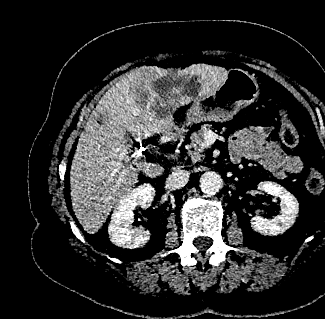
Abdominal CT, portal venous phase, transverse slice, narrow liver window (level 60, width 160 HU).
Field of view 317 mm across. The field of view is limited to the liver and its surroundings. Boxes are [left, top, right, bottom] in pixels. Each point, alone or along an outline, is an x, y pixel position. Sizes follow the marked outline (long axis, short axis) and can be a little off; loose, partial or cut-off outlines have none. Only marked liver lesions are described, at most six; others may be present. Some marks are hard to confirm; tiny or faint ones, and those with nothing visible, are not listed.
This slice shows at least two marked liver lesions. (1) 70 by 45 mm poorly enhancing, hypoattenuating mass mainly in the left lobe, subcapsular, outline 143,69 150,70 154,78 164,75 169,70 177,70 190,75 195,75 199,78 201,88 196,97 181,105 169,117 161,119 154,115 148,104 142,107 138,105 130,91 131,83 141,73. (2) Hypoattenuating lesion in the right lobe, toward the front, at (102, 117). This slice passes near its lower end. Lesion 1's attenuation is about 50 HU; the adjacent liver is about 80 HU.